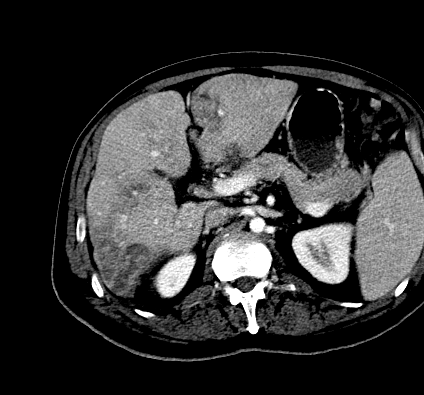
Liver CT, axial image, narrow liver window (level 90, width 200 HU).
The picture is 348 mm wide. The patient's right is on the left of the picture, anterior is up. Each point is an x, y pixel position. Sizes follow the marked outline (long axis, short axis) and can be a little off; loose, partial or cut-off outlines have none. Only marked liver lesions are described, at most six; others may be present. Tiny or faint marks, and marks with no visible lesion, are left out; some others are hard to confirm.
Description: There are four marked areas on this slice; they are parts of three liver lesions. (1a) Hypoattenuating part, in the right hepatic lobe, posteriorly, at (121, 267). This slice passes near its lower end. (2) 3.4 x 2.2 cm hypoattenuating mass lesion mainly in the left lobe, at (205, 108). (1b) Hypoattenuating part in the right liver lobe, at (128, 192). It is larger on the slices above. (3) 1.3 x 1.1 cm hypoattenuating lesion in the left lobe, at (233, 150). Part 1a measures about 65 HU against about 100 HU in the liver around it.
Conclusion: Multiple liver lesions in both lobes. All are hypoattenuating to the liver.